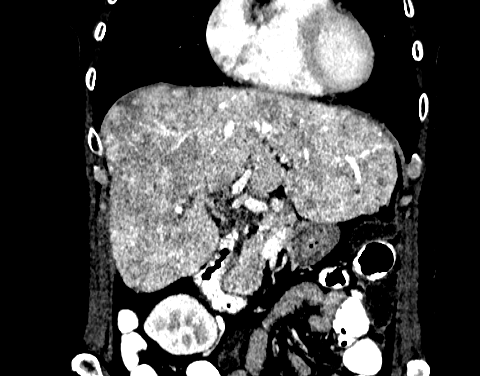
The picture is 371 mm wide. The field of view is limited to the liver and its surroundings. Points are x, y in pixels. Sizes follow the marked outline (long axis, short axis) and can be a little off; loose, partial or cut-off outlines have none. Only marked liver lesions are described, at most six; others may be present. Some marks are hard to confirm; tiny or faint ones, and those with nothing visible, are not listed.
CT of the upper abdomen with intravenous contrast, portal venous phase, coronal reformatted image, liver window.
Findings: There are at least seven marked areas on this plane; they are parts of at least six liver lesions. (1) 2.4 x 2.0 cm hypoattenuating lesion in the left lobe, at (267, 107). (2a) Slightly hypoattenuating part, in the left hepatic lobe, at (349, 123). (3) Hypoattenuating lesion in the liver, at (178, 239). This plane passes near its edge. (4) Rounded hypoattenuating lesion, 1.0 x 0.9 cm, in the left lobe, at (308, 203). (5) Hypoattenuating focal lesion, in the left lobe, at (295, 124). Only its margin lies in this plane. (2b) Hypoattenuating part, 0.6 cm, in the left lobe, at (357, 190). Lesion 1 is hypoattenuating to the liver parenchyma by about 20 HU (110 versus 130 HU).
IMPRESSION: Multiple liver lesions. All are hypoattenuating to the liver.